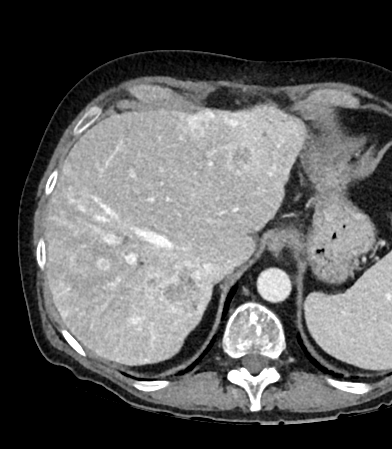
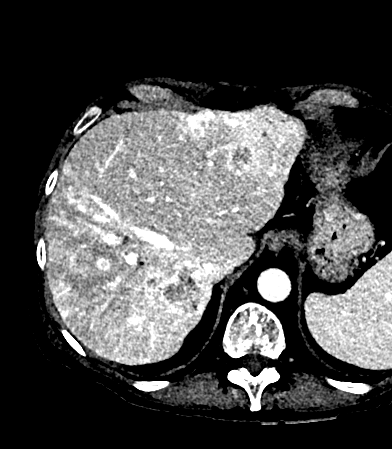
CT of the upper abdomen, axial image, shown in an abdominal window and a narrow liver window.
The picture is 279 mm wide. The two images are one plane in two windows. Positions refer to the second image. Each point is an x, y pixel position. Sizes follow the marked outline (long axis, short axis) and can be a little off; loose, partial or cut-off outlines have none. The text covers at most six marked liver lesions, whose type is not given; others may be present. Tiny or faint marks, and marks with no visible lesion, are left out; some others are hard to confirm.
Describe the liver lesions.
This slice shows four marked areas, which belong to three liver lesions. (1a) Hypoattenuating part, 32 by 25 mm, mainly in the right lobe, at (186, 291). (2) Hypoattenuating lesion in the right liver lobe, at (86, 285). (3) 16 by 13 mm hypoattenuating focal lesion in the left liver lobe, at (241, 157). (1b) Hypoattenuating part, 6 by 4 mm, in the right lobe, at (153, 282).
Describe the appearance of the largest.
Part 1a's attenuation is about 120 HU; the adjacent liver is about 150 HU. Its attenuation is heterogeneous, from about 85 to 155 HU.